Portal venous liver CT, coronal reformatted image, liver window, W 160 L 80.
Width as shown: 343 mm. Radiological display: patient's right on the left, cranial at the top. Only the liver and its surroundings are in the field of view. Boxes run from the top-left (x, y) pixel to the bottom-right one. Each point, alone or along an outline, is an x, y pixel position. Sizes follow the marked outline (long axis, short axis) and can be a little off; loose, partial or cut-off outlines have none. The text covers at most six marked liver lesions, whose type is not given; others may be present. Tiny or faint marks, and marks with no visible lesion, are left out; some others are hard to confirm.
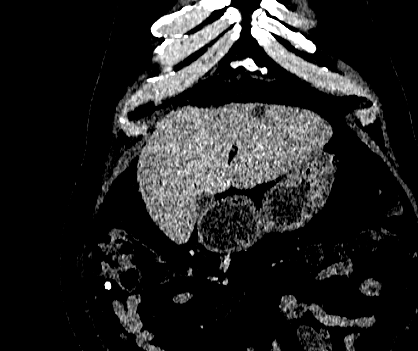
Description: This plane shows a hypoattenuating focal lesion in the left lobe, about 12 by 11 mm. It measures about 30 HU against about 90 HU in the liver around it. Location on the image: (251, 105) to (265, 118).
IMPRESSION: Hypoattenuating focal lesion in the left lobe, 1.2 cm on this plane.